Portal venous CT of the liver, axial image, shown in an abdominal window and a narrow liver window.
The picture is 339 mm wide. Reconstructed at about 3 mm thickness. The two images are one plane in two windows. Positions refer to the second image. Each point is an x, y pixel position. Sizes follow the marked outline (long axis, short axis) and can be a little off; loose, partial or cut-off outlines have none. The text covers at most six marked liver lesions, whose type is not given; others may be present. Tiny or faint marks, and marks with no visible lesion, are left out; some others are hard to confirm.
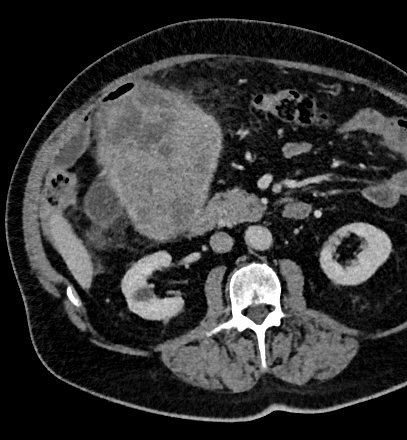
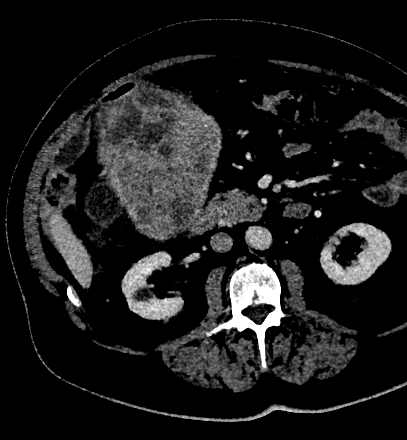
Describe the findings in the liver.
This slice shows a lesion in the liver, about 130 by 101 mm.
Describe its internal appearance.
It is partially enhancing, ranging from about 25 to 85 HU.